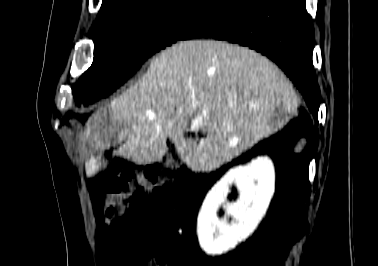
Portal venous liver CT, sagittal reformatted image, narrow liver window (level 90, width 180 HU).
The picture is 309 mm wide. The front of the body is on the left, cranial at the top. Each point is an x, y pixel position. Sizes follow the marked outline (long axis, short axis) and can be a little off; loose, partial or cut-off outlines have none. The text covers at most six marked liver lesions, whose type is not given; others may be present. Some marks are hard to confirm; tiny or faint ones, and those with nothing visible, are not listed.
Findings: Two marked liver lesions are seen on this plane. (1) Hypoattenuating mass, 4.5 x 3.1 cm, in the right lobe, anteriorly, at (104, 130). (2) 1.8 x 1.2 cm hypoattenuating lesion in the right liver lobe, toward the back, at (279, 116). Lesion 1 measures about 85 HU against about 115 HU in the liver around it.
Conclusion: Two liver lesions in the right lobe, the largest 4.5 cm on this plane.